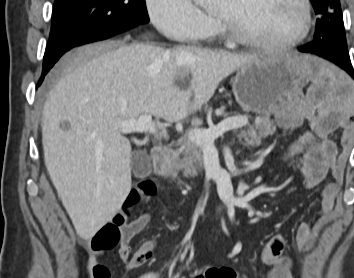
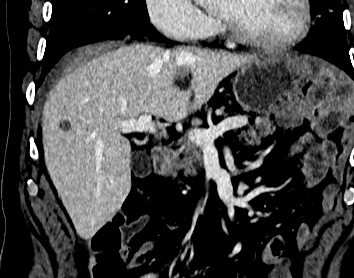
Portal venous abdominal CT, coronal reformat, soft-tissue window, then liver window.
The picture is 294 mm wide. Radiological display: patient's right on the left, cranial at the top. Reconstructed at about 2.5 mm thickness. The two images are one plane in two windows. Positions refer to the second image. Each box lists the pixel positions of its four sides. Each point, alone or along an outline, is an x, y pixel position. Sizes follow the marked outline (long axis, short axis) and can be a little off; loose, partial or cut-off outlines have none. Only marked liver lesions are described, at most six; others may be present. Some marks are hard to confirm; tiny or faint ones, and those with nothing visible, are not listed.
FINDINGS: Two focal liver lesions are marked on this plane. (1) Rounded hypoattenuating focal lesion in the liver, at (183, 80). This plane passes near its edge. (2) Rounded hypoattenuating lesion, 10 by 10 mm, in the right liver lobe, within left=59, top=120, right=70, bottom=130. Lesion 1 measures about 20 HU against about 105 HU in the liver around it. Its margin is well defined.
IMPRESSION: Two liver lesions on this plane.